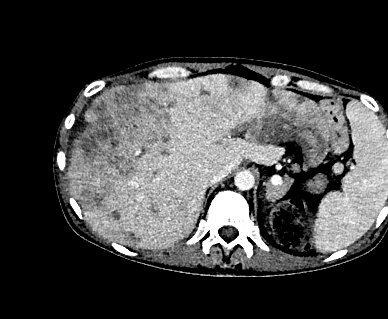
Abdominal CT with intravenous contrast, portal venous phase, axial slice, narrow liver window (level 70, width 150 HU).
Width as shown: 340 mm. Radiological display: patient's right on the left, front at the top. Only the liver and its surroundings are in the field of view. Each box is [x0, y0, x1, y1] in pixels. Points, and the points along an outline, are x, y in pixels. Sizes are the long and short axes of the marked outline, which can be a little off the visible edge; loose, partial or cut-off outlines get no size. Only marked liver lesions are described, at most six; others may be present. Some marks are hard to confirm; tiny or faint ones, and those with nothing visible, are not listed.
FINDINGS: This slice shows nine marked areas, which belong to seven liver lesions. (1a) Large faintly hypoattenuating part, mainly in the right lobe, at (128, 114). (2) Poorly enhancing, hypoattenuating mass lesion, in the left lobe, at (276, 128). (1b) Hypoattenuating part in the right hepatic lobe, at (93, 198). (3) 15 x 10 mm poorly enhancing, hypoattenuating focal lesion in the left lobe, outline 232,77 237,78 243,84 242,89 235,89 228,84 229,79. (4) Hypoattenuating lesion, in the right hepatic lobe, at (130, 238). (1c) Hypoattenuating part, 8 mm, in the right hepatic lobe, outline 115,211 119,214 118,218 114,218 111,216 111,214. Part 1a's attenuation is about 70 HU; the adjacent liver is about 85 HU. It may consist of adjoining lesions.
Summary: Multiple liver lesions in both lobes. All are hypoattenuating to the liver.